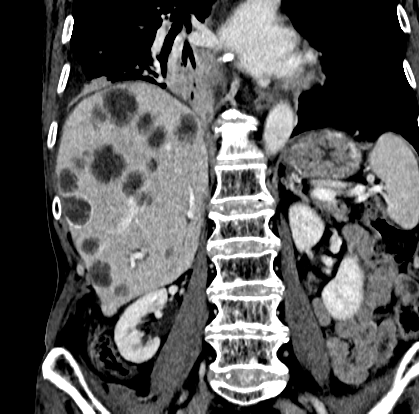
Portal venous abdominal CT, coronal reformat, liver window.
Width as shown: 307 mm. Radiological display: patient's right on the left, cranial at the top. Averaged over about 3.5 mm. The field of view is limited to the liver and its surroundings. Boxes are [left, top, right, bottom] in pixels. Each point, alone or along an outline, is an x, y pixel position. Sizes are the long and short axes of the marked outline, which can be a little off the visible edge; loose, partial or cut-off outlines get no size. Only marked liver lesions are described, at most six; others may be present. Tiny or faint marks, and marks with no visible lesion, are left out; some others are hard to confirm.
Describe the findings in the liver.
This plane shows nine marked areas, which belong to four liver lesions. (1a) Hypoattenuating part in the right hepatic lobe, 58 x 29 mm overall, outline 114,87 123,87 130,91 135,98 138,111 140,113 149,113 154,122 164,128 167,137 160,148 149,148 145,135 133,123 125,126 116,126 109,121 96,121 92,114 93,109 101,103 105,91 113,89. (1b) Hypoattenuating part, 63 x 27 mm overall, in the right liver lobe, outline 103,145 110,145 121,154 127,171 144,173 145,186 151,195 150,202 140,205 123,192 119,182 97,181 86,163 82,167 76,166 77,158 83,158 86,162 94,150. (1c) Hypoattenuating part in the right lobe, at (66, 178). (1d) Oval poorly enhancing, hypoattenuating part, 22 x 17 mm, in the right liver lobe, within [173, 113, 197, 142]. (2a) Ovoid hypoattenuating, poorly enhancing part, 23 x 18 mm, in the right liver lobe, within [88, 259, 111, 287]. (2b) Round hypoattenuating, poorly enhancing part, 15 x 13 mm, in the right hepatic lobe, within [81, 238, 99, 254].
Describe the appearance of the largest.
Part 1a measures about 40 HU against about 100 HU in the liver around it. It enhances only in part, measuring from about 25 to 75 HU. It could be a cluster of lesions or two adjacent lesions that have merged.